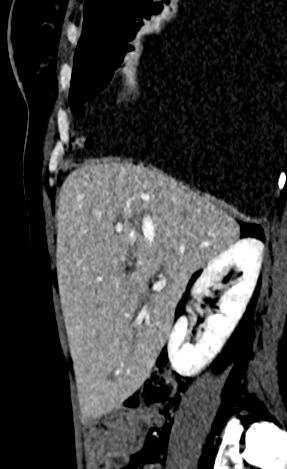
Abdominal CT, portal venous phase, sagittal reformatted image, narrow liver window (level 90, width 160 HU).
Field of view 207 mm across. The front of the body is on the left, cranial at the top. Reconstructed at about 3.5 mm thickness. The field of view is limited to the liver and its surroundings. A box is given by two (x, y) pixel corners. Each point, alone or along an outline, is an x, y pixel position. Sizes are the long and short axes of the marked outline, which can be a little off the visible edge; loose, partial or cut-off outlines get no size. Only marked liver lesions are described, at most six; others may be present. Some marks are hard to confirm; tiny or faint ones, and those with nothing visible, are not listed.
Two marked liver lesions are seen on this plane. (1) Ovoid hypoattenuating lesion, 14 x 10 mm, in the liver, within (122, 255)-(136, 273). (2) Hypoattenuating focal lesion, 6 mm, in the liver, within (107, 374)-(114, 380). At this size, lesion 2 is too small to characterize. Lesion 1 is hypoattenuating to the liver parenchyma by about 30 HU (65 versus 95 HU).